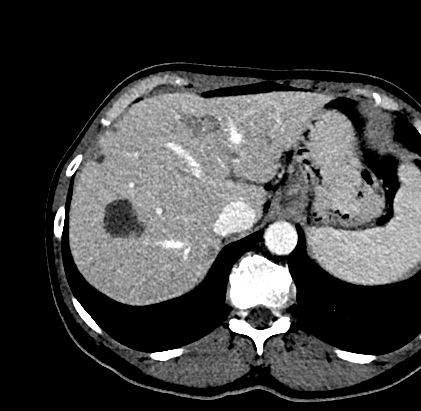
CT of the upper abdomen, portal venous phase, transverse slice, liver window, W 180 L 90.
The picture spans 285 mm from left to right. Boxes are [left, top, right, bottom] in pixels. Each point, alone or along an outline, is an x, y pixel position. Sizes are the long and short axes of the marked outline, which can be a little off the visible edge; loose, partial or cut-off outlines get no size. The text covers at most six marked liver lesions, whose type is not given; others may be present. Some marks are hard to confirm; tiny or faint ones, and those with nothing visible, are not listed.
FINDINGS: Three focal liver lesions are marked on this slice. (1) Round hypoattenuating mass lesion, 30 by 26 mm, in the right hepatic lobe, outline 119,199 125,199 130,202 138,218 143,224 144,229 139,235 114,236 106,231 104,227 104,213 106,206 109,203. (2) Faintly hypoattenuating lesion, in the liver, at (205, 124). (3) Hypoattenuating focal lesion, 8 by 6 mm, in the right hepatic lobe, toward the front, within [94, 153, 104, 162]. Lesion 3 is too small to characterize. Lesion 1 is hypoattenuating to the liver parenchyma by about 70 HU (40 versus 110 HU). It is well defined.
IMPRESSION: Three liver lesions on this slice. All are hypoattenuating to the liver.